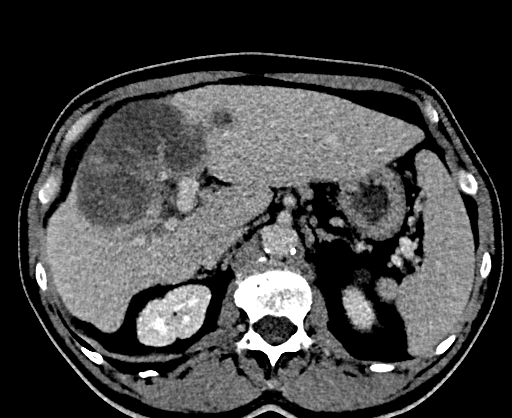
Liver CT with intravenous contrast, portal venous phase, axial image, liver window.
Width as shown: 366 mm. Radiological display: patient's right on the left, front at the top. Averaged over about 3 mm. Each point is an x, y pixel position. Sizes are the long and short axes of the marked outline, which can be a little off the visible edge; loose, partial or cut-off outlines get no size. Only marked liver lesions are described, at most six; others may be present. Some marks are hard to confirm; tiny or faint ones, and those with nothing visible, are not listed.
Two marked liver lesions are seen on this slice. (1) 106 x 69 mm poorly enhancing, hypoattenuating lesion mainly in the right lobe, abutting the liver capsule, at (119, 180). (2) 16 x 15 mm poorly enhancing, hypoattenuating lesion in the left liver lobe, at (221, 119). Lesion 1 measures about 45 HU against about 90 HU in the liver around it.